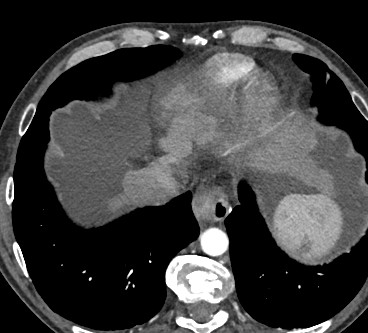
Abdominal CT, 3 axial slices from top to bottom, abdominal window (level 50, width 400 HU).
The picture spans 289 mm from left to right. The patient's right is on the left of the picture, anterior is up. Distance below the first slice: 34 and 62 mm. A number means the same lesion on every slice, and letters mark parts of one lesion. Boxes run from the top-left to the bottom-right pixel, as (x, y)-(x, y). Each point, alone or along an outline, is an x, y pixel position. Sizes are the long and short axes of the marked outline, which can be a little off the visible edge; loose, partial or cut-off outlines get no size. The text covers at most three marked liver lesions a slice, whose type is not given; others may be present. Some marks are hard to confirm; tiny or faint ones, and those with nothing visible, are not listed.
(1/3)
No liver lesion is outlined on this slice. Liver attenuation is about 50 HU.
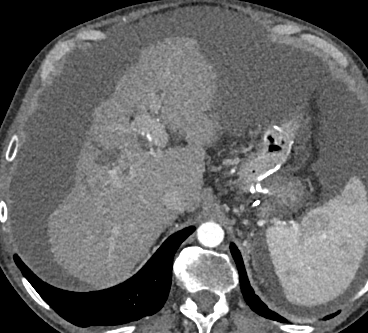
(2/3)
(1) There is a heterogeneous mass lesion mainly in the right lobe. It is heterogeneous, ranging from about 5 to 75 HU. Position: (100, 159).
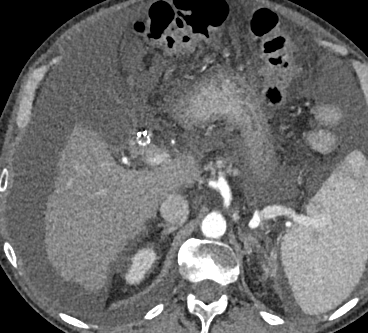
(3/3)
No focal liver lesion is marked on this slice. The liver measures about 65 HU.
Impression: The scan holds one marked liver lesion in the right lobe.